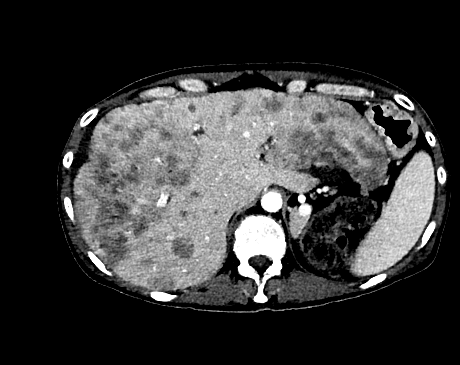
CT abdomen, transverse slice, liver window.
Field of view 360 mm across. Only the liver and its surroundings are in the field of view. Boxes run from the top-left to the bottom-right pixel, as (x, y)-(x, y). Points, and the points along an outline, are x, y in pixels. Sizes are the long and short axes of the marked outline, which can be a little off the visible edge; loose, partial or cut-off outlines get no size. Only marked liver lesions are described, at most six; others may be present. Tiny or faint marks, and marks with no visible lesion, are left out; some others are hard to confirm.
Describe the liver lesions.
There are at least nine marked areas on this slice; they are parts of at least eight liver lesions. (1a) Hypoattenuating part, 127 x 83 mm overall, mainly in the right lobe, within (83, 111)-(198, 265). (2) Hypoattenuating mass mostly in the left hepatic lobe, 92 x 48 mm overall, outline (333, 105) (345, 106) (356, 115) (348, 136) (363, 138) (379, 148) (385, 159) (382, 176) (372, 189) (367, 188) (364, 180) (340, 163) (323, 169) (298, 171) (270, 157) (270, 147) (279, 129) (309, 125) (314, 113) (328, 116). (3) 19 x 17 mm round hypoattenuating lesion in the right lobe, posteriorly, within (172, 237)-(193, 258). (4) Hypoattenuating lesion, 18 x 14 mm, in the left lobe, within (262, 95)-(282, 113). (5) Mildly hypoattenuating lesion in the right liver lobe, toward the back, at (163, 281). This slice passes near its upper end. (6) 8 mm hypoattenuating focal lesion in the right hepatic lobe, within (179, 209)-(187, 217).
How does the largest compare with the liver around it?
Part 1a is hypoattenuating to the liver parenchyma by about 25 HU (80 versus 105 HU). It may consist of adjoining lesions.